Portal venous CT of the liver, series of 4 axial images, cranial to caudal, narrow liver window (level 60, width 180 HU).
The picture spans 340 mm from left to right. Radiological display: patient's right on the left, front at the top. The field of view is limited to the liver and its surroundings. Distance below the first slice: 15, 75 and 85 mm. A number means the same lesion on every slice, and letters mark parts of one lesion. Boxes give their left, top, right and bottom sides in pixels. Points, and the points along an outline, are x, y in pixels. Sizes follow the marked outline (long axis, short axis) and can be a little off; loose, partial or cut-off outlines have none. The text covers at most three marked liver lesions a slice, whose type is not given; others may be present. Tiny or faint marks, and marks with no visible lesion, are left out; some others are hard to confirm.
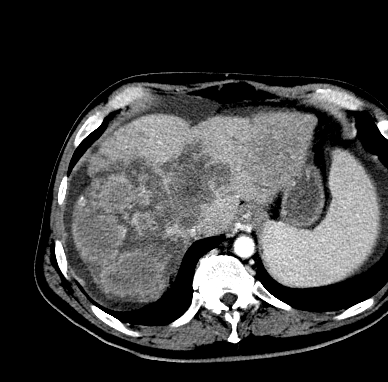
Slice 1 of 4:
(1) This slice shows a large lobulated hypoattenuating mass in the liver. Its attenuation is about 50 HU; the adjacent liver is about 80 HU. Its outline is notched, as when neighboring lesions touch. It lies at (193, 178).
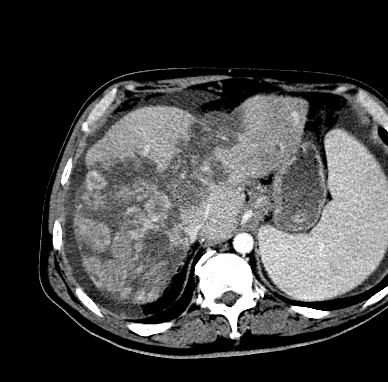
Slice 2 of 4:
(1) This slice shows a large hypoattenuating, poorly enhancing mass in the liver. It measures about 50 HU against about 80 HU in the liver around it. It may consist of adjoining lesions. Position: (102, 215).
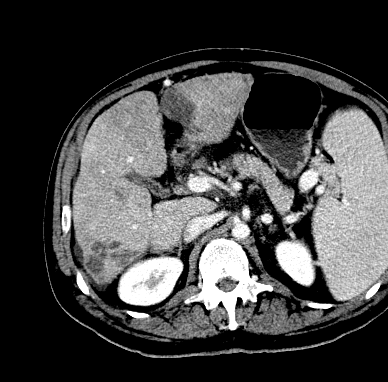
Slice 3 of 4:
One marked liver lesion appears as at least two separate parts on this slice. (1a) Poorly enhancing, hypoattenuating part, in the right lobe, toward the back, at (101, 252). This slice passes near its lower end. (1b) Oval hypoattenuating part mainly in the left lobe, subcapsular, at (179, 107). This slice passes near its lower end. Part 1a measures about 45 HU against about 85 HU in the liver around it. It may consist of adjoining lesions.
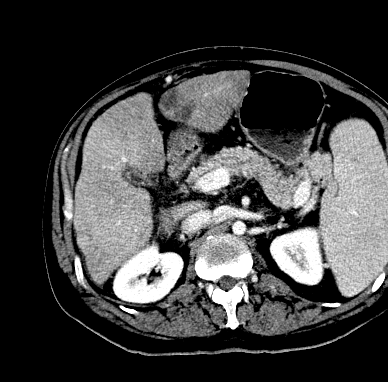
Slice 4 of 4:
(1) This slice shows a hypoattenuating lesion mostly in the left hepatic lobe. It is larger on the slices above. Its attenuation is about 40 HU; the adjacent liver is about 65 HU. It lies at (182, 110).
IMPRESSION: Marked liver lesions in both lobes, with areas that join one another between slices.